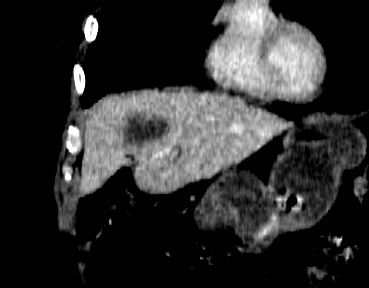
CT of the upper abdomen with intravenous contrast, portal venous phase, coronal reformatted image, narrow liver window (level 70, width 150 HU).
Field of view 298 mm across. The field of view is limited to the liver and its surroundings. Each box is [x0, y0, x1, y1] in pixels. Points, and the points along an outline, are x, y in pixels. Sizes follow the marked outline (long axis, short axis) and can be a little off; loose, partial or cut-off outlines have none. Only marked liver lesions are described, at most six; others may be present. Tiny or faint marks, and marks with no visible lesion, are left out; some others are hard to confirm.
{"findings": "Hypoattenuating lesion mainly in the right lobe, about 39 by 31 mm.", "appearance": "It measures about 30 HU against about 85 HU in the liver around it.", "position": "133,111 135,111 136,114 146,114 147,117 163,117 163,120 166,121 166,123 168,124 168,132 163,141 160,142 160,144 147,144 146,147 129,147 128,144 125,144 125,142 123,141 123,133 129,114 132,114.", "impression": "Hypoattenuating lesion, 3.9 cm, mainly in the right lobe."}